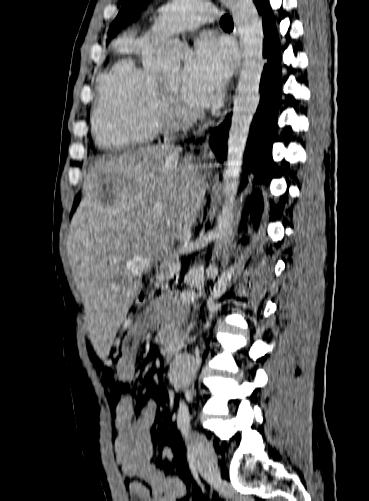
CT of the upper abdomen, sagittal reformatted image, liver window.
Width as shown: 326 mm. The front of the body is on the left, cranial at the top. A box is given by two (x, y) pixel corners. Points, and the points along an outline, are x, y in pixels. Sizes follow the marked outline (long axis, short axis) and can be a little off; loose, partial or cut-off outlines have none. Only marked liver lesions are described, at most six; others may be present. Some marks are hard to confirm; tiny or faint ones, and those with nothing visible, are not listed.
This plane shows two marked liver lesions. (1) Mildly hypoattenuating lesion in the left liver lobe, at (110, 187). (2) Round hyperattenuating lesion, 17 by 14 mm, in the left hepatic lobe, within (128, 258)-(146, 273). Lesion 1 measures about 65 HU against about 80 HU in the liver around it.